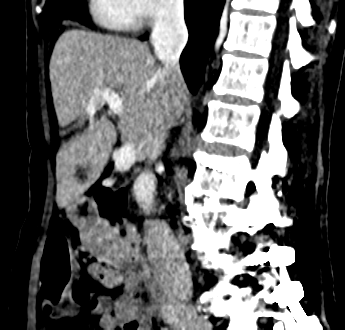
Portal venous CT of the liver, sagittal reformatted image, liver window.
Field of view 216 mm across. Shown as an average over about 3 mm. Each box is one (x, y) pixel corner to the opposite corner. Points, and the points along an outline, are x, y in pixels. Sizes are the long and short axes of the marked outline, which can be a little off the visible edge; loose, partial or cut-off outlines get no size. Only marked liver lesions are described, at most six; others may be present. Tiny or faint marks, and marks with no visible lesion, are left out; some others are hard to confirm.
- Findings: A hypoattenuating, poorly enhancing lesion is seen in the left liver lobe; it measures about 12 x 12 mm on this plane.
- Appearance: It measures about 50 HU against about 105 HU in the liver around it.
- Position: Its edge follows 78,165 88,165 91,168 89,180 84,181 83,183 78,181 75,177 75,170.
- Impression: Hypoattenuating, poorly enhancing lesion in the left liver lobe, 1.2 cm on this plane.